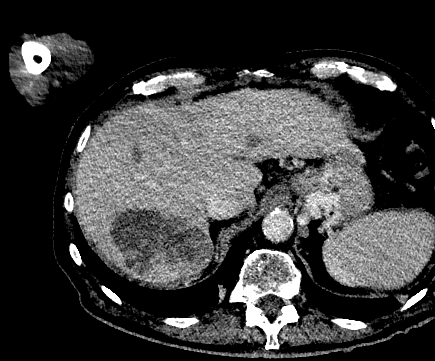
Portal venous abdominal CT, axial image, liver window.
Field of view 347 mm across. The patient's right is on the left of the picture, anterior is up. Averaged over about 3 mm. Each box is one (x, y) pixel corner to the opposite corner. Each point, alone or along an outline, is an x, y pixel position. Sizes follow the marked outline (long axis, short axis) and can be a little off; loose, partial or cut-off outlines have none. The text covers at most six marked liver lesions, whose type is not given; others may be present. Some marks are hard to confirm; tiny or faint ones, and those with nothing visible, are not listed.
Findings: Oval hypoattenuating, poorly enhancing mass lesion in the right lobe, about 82 x 51 mm. Its attenuation is about 40 HU; the adjacent liver is about 80 HU. Position: (110, 209) to (211, 272).
Impression: Oval hypoattenuating, poorly enhancing mass lesion in the right lobe, up to 8.2 cm here.